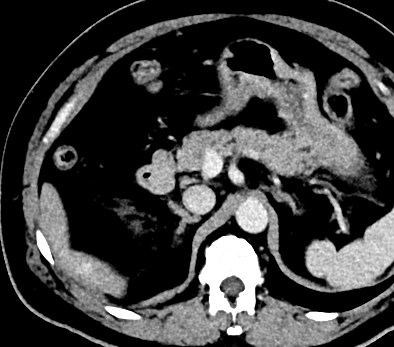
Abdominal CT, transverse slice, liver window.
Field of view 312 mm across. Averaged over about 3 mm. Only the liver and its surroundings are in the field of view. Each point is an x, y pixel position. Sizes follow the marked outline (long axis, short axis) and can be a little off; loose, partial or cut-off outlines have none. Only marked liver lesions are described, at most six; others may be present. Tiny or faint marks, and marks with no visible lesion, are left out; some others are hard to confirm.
A hyperattenuating lesion is seen in the right liver lobe, posteriorly; it measures about 16 x 12 mm on this slice. It measures about 100 HU against about 70 HU in the liver around it. Location on the image: (85, 270).